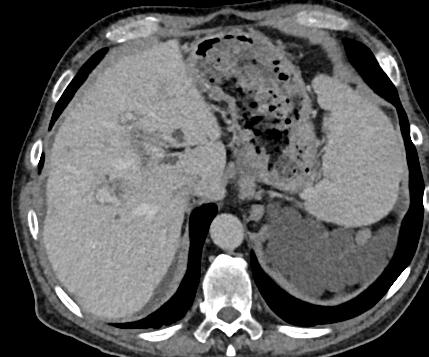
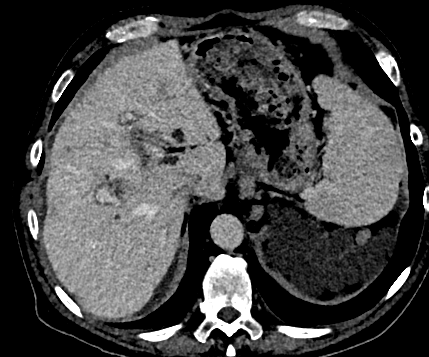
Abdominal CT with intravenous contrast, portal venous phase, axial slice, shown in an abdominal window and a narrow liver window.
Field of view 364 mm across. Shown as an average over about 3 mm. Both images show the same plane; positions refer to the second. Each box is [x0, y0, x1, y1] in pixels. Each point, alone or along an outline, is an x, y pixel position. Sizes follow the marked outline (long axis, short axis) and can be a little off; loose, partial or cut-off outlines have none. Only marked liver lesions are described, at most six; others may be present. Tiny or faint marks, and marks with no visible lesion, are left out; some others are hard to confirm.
On this image: There is a hypoattenuating lesion in the liver, measuring about 1.2 x 0.9 cm. Its attenuation is about 10 HU; the adjacent liver is about 100 HU. It is well circumscribed. Location on the image: [172, 129, 183, 142].
Conclusion: Hypoattenuating lesion in the liver, 1.2 cm on this slice.